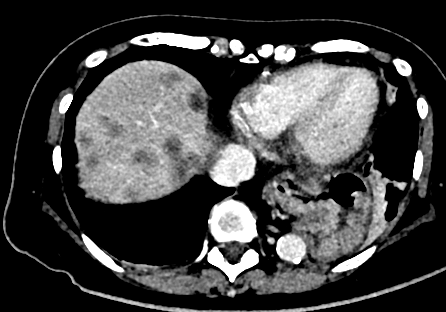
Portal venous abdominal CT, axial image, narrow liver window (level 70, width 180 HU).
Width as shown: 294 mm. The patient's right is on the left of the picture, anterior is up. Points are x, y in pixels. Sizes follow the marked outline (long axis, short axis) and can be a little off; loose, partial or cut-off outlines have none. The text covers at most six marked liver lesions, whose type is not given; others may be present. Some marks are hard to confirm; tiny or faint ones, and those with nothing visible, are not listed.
{"findings": "Eight focal liver lesions are marked on this slice. (1) Lobulated poorly enhancing, hypoattenuating lesion, 33 by 21 mm overall, in the liver, subcapsular, at (184, 167). (2) Oval hypoattenuating lesion, 17 by 13 mm, in the right hepatic lobe, at (143, 158). (3) 14 by 12 mm round hypoattenuating focal lesion in the liver, abutting the liver capsule, at (196, 100). (4) 11 by 10 mm poorly enhancing, hypoattenuating focal lesion in the right liver lobe, at (92, 160). (5) Oval poorly enhancing, hypoattenuating lesion, 12 by 9 mm, in the liver, at (174, 76). (6) Hypoattenuating lesion, in the right hepatic lobe, abutting the liver capsule, at (131, 195). It is larger on the slices below.", "appearance": "Lesion 1 measures about 55 HU against about 100 HU in the liver around it. Its outline is notched, as when neighboring lesions touch.", "impression": "Eight liver lesions, the largest 3.3 cm on this slice. All are hypoattenuating to the liver."}